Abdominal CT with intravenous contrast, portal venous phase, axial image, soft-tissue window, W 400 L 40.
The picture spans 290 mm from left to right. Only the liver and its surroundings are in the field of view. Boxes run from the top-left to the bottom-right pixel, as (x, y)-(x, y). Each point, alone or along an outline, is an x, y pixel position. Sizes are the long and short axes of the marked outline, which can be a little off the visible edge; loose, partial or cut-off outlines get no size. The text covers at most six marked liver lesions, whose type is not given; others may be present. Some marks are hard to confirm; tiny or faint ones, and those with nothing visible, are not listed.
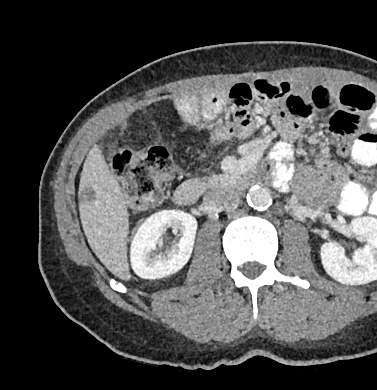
Round poorly enhancing, hypoattenuating lesion in the right lobe, subcapsular, about 13 x 13 mm. It measures about 50 HU against about 115 HU in the liver around it. It is well circumscribed. Position: (80, 186)-(95, 202).